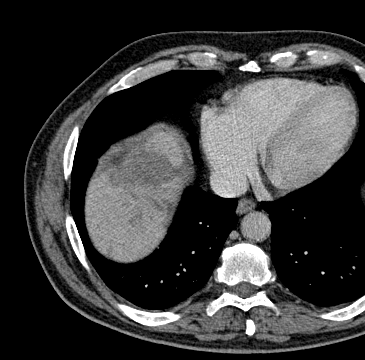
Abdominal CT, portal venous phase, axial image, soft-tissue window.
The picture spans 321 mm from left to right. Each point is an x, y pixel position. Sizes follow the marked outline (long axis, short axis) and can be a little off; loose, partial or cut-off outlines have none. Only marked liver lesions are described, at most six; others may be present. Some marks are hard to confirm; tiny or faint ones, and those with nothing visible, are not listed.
At least two marked liver lesions are seen on this slice. (1) Large lobulated poorly enhancing, hypoattenuating lesion mostly in the right hepatic lobe, at (143, 172). (2) Hypoattenuating focal lesion, in the right hepatic lobe, at (136, 221). Lesion 1 measures about 45 HU against about 85 HU in the liver around it. Its outline is notched, as when neighboring lesions touch.